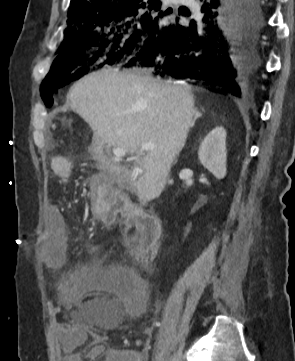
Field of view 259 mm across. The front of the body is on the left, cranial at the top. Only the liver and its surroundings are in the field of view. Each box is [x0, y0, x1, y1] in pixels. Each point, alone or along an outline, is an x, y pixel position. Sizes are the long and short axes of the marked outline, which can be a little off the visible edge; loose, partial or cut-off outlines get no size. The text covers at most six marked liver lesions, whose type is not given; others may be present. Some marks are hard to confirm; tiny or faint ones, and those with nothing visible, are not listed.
Portal venous CT of the liver, sagittal reformatted image, abdominal window (level 40, width 400 HU).
Description: No focal liver lesion is marked on this plane.